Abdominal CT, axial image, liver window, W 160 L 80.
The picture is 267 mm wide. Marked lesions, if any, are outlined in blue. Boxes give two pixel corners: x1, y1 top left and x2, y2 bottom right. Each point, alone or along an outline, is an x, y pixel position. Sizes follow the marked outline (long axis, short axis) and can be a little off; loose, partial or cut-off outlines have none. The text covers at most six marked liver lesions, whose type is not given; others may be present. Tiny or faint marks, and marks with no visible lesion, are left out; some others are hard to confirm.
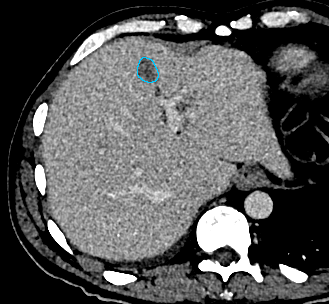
There is an oval hypoattenuating lesion in the liver, measuring about 20 x 15 mm. It is hypoattenuating to the liver parenchyma by about 35 HU (55 versus 90 HU).